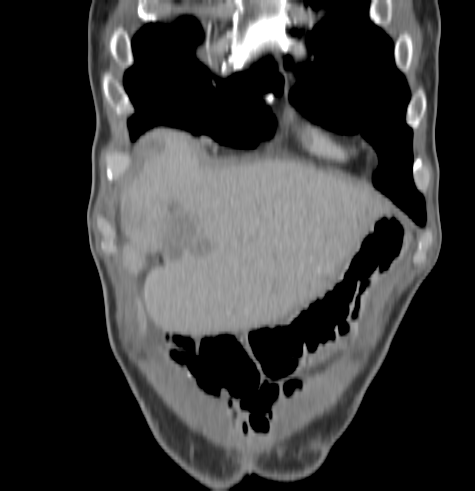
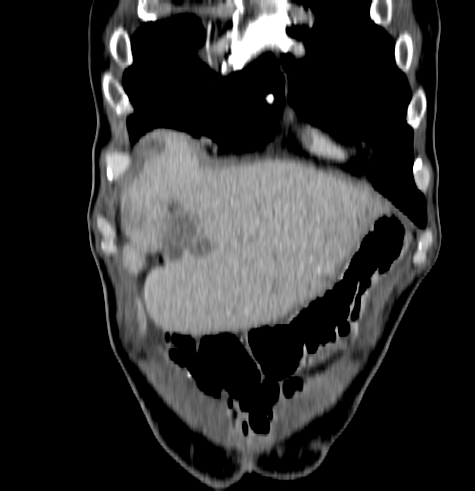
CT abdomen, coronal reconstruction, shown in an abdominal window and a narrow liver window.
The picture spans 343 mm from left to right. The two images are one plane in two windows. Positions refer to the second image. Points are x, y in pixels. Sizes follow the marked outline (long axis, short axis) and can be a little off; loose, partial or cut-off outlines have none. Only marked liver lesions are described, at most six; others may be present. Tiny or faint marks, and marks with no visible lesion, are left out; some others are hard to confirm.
Findings: Three focal liver lesions are marked on this plane. (1) 48 by 33 mm hypoattenuating lesion in the liver, at (180, 235). (2) Hypoattenuating focal lesion, in the liver, at (156, 145). (3) Hypoattenuating lesion, in the left liver lobe, at (326, 280). Lesion 1 is hypoattenuating to the liver parenchyma by about 35 HU (60 versus 95 HU).
Summary: Three liver lesions, the largest 4.8 cm on this plane. All are hypoattenuating to the liver.